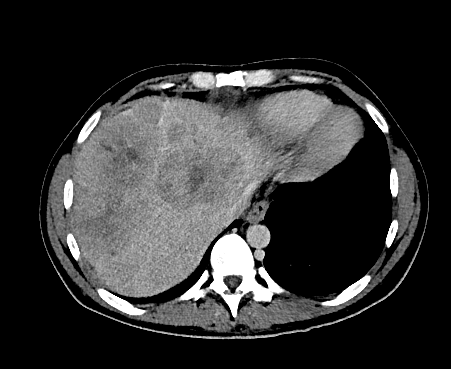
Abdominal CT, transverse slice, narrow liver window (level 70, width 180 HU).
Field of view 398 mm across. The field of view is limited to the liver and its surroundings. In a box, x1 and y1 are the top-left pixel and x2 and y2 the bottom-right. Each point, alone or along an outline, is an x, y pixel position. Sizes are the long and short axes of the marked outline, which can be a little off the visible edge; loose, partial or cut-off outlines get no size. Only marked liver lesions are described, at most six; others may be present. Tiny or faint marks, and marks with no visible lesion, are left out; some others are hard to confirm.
FINDINGS: This slice shows two marked areas that join into one lesion outside it. (1a) Large slightly hypoattenuating part in the liver, at (119, 172). (1b) Mildly hypoattenuating part, 17 x 14 mm, in the liver, within x1=168 y1=124 x2=185 y2=141. Part 1a is hypoattenuating to the liver parenchyma by about 15 HU (70 versus 85 HU). It could be a cluster of lesions or two adjacent lesions that have merged.